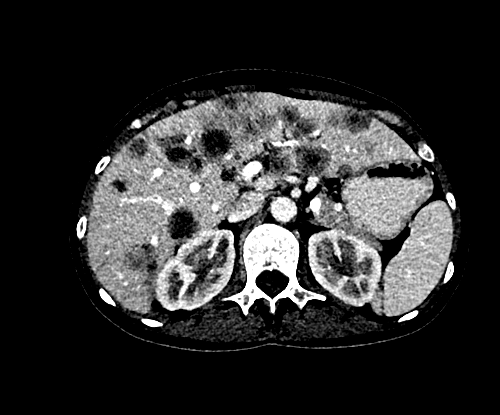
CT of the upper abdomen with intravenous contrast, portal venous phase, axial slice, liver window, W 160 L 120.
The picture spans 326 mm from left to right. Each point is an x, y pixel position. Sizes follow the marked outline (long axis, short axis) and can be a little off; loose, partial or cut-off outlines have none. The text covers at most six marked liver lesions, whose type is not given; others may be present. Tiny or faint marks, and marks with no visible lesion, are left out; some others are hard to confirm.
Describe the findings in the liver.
There are nine marked areas on this slice; they are parts of six liver lesions. (1a) Large hypoattenuating part, in the liver, at (279, 125). (2) 2.2 x 2.0 cm hypoattenuating, poorly enhancing lesion in the right lobe, at (183, 226). (3a) Ovoid hypoattenuating part, 2.9 x 1.6 cm, in the left liver lobe, at (355, 121). (4) Lobulated hypoattenuating lesion, in the right lobe, toward the back, at (147, 260). (5a) Round hypoattenuating part, in the right lobe, anteriorly, at (139, 148). This slice passes near its upper end. (1b) 1.0 x 1.0 cm round poorly enhancing, hypoattenuating part in the liver, at (228, 174).
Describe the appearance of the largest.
Part 1a measures about 100 HU against about 140 HU in the liver around it. It is partially enhancing, ranging from about 35 to 155 HU. It may consist of adjoining lesions.